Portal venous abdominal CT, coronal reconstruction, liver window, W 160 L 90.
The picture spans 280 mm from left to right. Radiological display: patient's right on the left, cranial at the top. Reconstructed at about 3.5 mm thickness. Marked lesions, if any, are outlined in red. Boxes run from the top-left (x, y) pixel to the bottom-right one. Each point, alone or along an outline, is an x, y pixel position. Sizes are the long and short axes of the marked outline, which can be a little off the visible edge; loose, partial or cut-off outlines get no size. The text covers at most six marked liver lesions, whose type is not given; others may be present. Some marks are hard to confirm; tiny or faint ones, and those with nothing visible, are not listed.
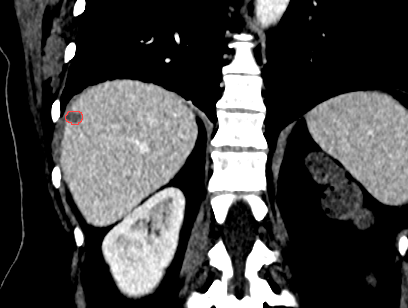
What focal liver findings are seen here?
There is an oval hypoattenuating lesion in the right hepatic lobe, measuring about 1.1 x 0.8 cm.
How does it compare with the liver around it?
It measures about 65 HU against about 115 HU in the liver around it.